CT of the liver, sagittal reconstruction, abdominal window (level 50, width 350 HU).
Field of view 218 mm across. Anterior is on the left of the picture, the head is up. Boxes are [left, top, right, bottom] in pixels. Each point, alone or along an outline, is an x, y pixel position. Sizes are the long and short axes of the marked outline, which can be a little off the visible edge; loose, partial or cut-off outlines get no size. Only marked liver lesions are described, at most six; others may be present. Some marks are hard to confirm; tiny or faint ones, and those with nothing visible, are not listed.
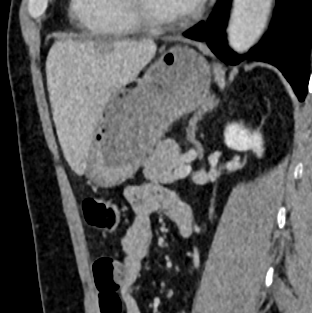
On this image: There is an oval hypoattenuating focal lesion in the left hepatic lobe, measuring about 15 x 11 mm. It is hypoattenuating to the liver parenchyma by about 35 HU (60 versus 95 HU). Outline: 97,40 110,41 113,46 112,52 97,52 94,48 94,43.
Conclusion: Oval hypoattenuating focal lesion, 1.5 cm, in the left hepatic lobe.